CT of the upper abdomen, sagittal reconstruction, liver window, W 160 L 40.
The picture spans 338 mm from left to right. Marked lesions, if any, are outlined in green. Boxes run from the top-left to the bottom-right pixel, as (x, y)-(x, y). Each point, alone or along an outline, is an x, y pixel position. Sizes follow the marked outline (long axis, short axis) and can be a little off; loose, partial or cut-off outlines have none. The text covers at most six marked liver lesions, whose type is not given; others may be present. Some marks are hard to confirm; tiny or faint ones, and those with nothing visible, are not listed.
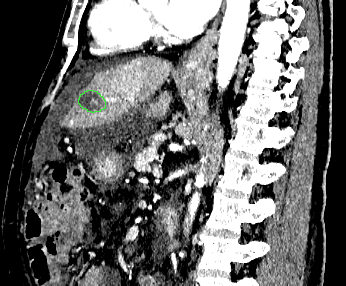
- Findings: An ovoid hypoattenuating focal lesion is seen in the left lobe; it measures about 2.6 x 1.9 cm on this plane.
- Appearance: It measures about 20 HU against about 60 HU in the liver around it.
- Impression: Ovoid hypoattenuating focal lesion in the left lobe, 2.6 cm on this plane.